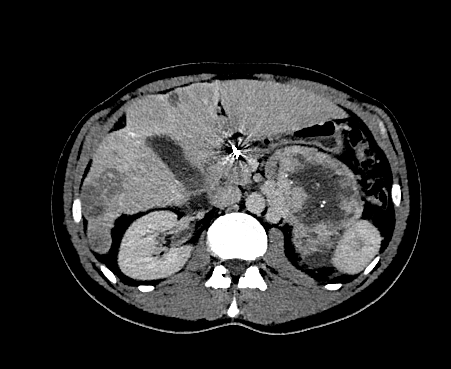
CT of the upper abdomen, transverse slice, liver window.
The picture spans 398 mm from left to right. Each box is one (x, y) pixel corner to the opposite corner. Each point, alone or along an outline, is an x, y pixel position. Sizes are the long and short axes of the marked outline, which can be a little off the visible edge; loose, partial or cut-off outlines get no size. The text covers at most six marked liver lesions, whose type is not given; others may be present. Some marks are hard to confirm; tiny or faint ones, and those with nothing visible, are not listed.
This slice shows at least three marked liver lesions. (1) 4.8 x 3.0 cm oval hypoattenuating lesion in the right liver lobe, within (80, 168) to (123, 217). (2) Rounded mildly hypoattenuating lesion, 2.0 x 1.8 cm, in the right hepatic lobe, toward the back, subcapsular, within (90, 231) to (109, 250). (3) 1.0 x 0.9 cm hypoattenuating focal lesion in the liver, within (168, 94) to (178, 105). Lesion 1's attenuation is about 55 HU; the adjacent liver is about 80 HU.